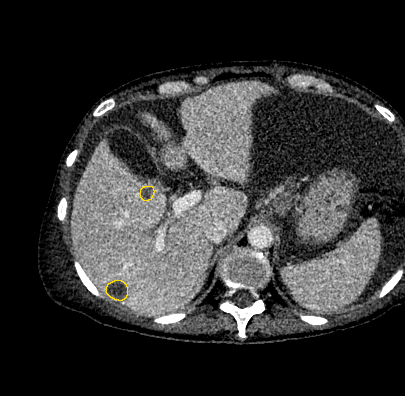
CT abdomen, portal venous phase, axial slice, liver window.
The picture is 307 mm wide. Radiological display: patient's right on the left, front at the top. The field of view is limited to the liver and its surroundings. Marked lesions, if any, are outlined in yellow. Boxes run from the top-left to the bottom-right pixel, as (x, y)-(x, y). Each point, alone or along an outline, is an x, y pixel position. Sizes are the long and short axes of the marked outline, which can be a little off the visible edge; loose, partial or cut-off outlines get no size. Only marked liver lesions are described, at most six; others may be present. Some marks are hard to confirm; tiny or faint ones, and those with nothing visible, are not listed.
FINDINGS: Two focal liver lesions are marked on this slice. (1) Rounded poorly enhancing, hypoattenuating lesion, 1.6 x 1.4 cm, in the right lobe, toward the back, at (118, 290). (2) 1.1 x 0.9 cm hypoattenuating, poorly enhancing lesion in the right liver lobe, at (146, 193). Lesion 1 is hypoattenuating to the liver parenchyma by about 75 HU (40 versus 115 HU).
Conclusion: Multiple liver lesions in the right lobe, up to 1.6 cm here.